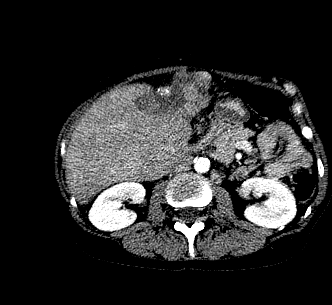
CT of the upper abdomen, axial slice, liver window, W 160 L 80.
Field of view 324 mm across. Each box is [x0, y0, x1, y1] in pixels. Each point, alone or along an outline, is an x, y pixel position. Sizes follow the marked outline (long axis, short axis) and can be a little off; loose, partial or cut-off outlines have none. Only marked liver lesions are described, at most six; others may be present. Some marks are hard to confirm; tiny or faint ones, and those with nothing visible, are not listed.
- Findings: There are three marked areas on this slice; they are parts of two liver lesions. (1) Hypoattenuating lesion in the liver, at (156, 102). (2a) Hypoattenuating part, in the left lobe, at (180, 101). (2b) Hypoattenuating part, in the left liver lobe, at (200, 89).
- Appearance: Lesion 1 measures about 55 HU against about 80 HU in the liver around it.
- Impression: Multiple liver lesions. All are hypoattenuating to the liver.